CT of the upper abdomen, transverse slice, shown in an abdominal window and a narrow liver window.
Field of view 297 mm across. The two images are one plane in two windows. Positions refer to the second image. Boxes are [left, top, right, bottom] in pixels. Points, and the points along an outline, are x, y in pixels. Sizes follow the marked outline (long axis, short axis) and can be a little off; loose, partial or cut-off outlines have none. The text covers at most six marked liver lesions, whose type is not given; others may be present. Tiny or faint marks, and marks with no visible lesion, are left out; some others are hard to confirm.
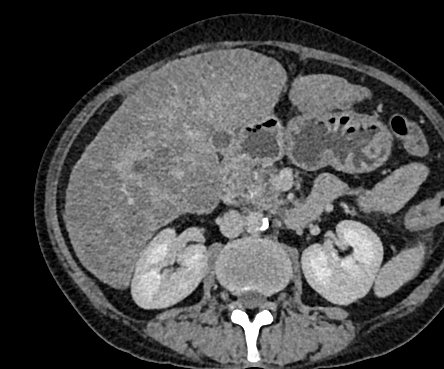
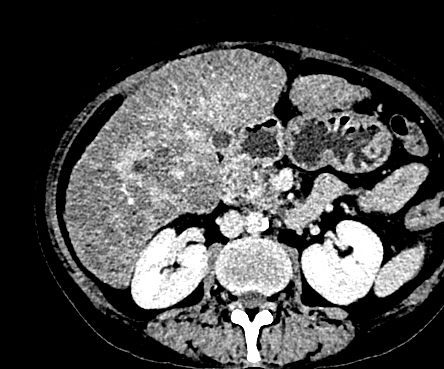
- Findings: One marked liver lesion appears as at least three separate parts on this slice. (1a) Large faintly hypoattenuating part, mostly in the right hepatic lobe, subcapsular, at (97, 192). (1b) Hypoattenuating part, in the right lobe, at (165, 211). (1c) Hypoattenuating part in the liver, at (169, 185).
- Appearance: Part 1a is hypoattenuating to the liver parenchyma by about 15 HU (45 versus 60 HU). It could be a cluster of lesions or two adjacent lesions that have merged.